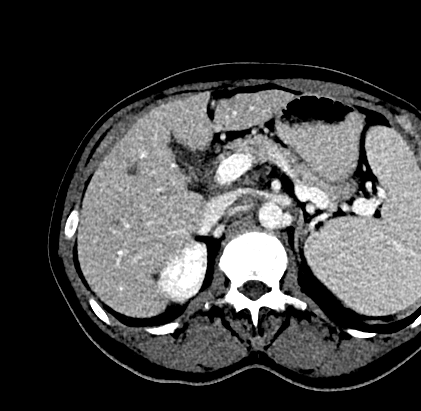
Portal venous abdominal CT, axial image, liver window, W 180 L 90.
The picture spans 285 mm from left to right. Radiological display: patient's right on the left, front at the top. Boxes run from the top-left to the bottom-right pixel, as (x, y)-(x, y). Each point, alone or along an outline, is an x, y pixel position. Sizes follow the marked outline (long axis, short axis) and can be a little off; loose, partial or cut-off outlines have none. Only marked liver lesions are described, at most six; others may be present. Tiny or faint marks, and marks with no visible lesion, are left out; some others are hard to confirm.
Hypoattenuating focal lesion in the right liver lobe, about 9 mm. Its bounding box is (126, 163)-(138, 175).